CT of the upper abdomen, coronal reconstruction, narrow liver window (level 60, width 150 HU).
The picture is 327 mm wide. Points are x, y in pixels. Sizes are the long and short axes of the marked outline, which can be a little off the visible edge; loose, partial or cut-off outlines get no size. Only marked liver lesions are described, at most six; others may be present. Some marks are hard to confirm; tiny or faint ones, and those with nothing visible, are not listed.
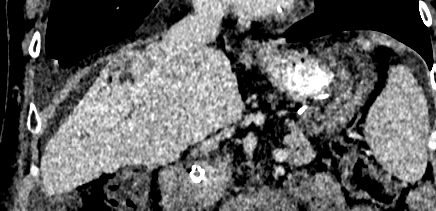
- Findings: A faintly hypoattenuating mass lesion is seen in the right lobe.
- Appearance: Its attenuation is about 75 HU; the adjacent liver is about 90 HU. Its attenuation is heterogeneous, from about 25 to 105 HU.
- Position: (118, 72).
- Impression: Faintly hypoattenuating mass lesion in the right lobe.